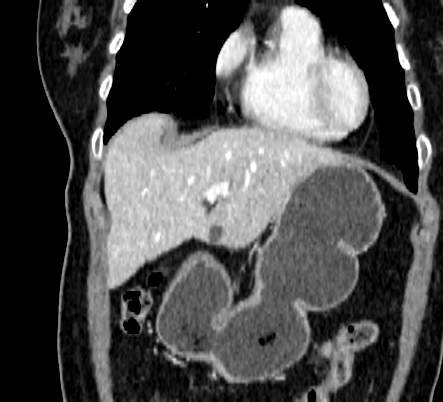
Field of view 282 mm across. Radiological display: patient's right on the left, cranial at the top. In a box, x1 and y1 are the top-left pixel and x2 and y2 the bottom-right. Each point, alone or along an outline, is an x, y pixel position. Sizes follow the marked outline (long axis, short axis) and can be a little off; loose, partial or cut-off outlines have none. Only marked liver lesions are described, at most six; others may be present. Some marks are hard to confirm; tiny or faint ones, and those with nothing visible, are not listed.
CT abdomen, coronal reconstruction, soft-tissue window.
- Findings: A hypoattenuating focal lesion is seen in the liver; it measures about 10 x 9 mm on this plane.
- Appearance: It measures about 15 HU against about 130 HU in the liver around it. Its margin is well defined.
- Position: x1=210 y1=226 x2=222 y2=241.
- Impression: Hypoattenuating focal lesion in the liver, up to 1.0 cm here.